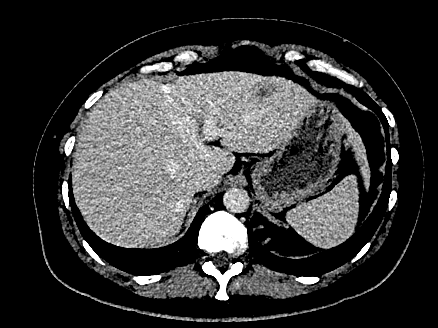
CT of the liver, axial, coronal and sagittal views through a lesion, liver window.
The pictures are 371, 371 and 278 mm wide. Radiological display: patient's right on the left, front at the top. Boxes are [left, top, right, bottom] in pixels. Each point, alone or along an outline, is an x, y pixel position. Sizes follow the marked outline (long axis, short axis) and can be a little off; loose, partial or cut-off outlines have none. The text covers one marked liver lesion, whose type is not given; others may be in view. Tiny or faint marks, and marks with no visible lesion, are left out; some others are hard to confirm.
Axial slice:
This slice shows an ovoid hypoattenuating lesion in the left liver lobe, about 1.7 x 1.1 cm. It measures about 60 HU against about 90 HU in the liver around it. Location on the image: [257, 83, 275, 98].
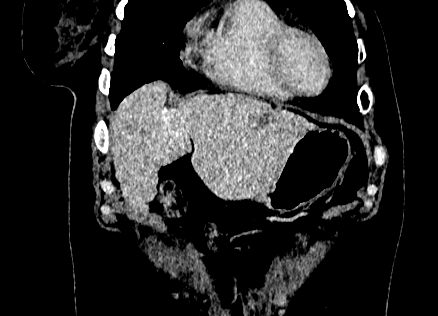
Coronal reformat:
Location on the image: (267, 118).
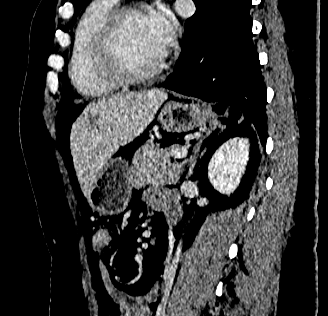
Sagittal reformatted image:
It lies at (90, 119).
IMPRESSION: Ovoid hypoattenuating lesion in the left liver lobe.